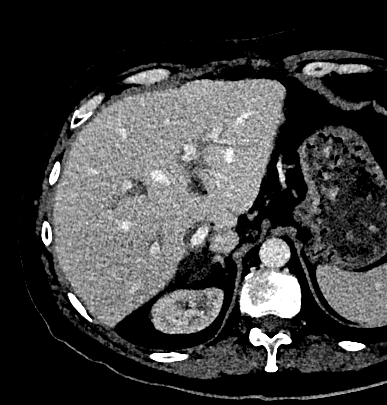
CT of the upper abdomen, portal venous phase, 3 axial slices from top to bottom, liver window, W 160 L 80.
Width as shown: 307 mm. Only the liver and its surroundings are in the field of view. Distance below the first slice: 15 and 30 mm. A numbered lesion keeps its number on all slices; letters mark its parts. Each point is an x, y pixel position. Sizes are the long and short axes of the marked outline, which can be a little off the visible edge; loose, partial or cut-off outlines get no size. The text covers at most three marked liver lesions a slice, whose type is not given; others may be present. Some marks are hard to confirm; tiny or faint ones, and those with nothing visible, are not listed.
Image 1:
No marked lesion here. The liver measures about 95 HU.
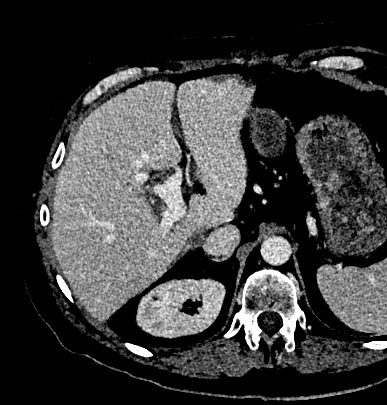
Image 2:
No liver lesion is outlined on this slice. The liver measures about 95 HU.
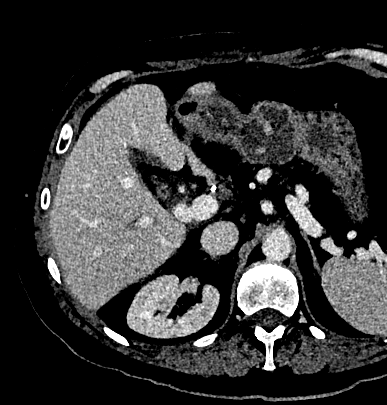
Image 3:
No marked lesion here. The liver measures about 95 HU.
Impression: No liver lesion was marked on any slice.